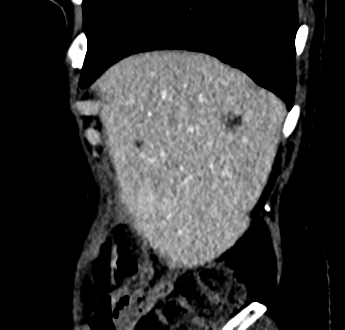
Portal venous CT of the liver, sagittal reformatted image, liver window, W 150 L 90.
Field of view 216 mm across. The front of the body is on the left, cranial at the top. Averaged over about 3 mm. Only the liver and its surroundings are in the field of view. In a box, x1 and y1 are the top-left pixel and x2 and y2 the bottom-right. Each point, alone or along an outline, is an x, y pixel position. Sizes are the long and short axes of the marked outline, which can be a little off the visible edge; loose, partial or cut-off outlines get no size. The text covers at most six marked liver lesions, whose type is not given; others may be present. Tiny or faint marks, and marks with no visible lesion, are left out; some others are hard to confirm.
Two focal liver lesions are marked on this plane. (1) Round poorly enhancing, hypoattenuating focal lesion, 12 x 11 mm, in the right liver lobe, toward the back, outline 229,114 239,115 241,117 242,122 238,129 228,130 223,124 223,118. (2) Hypoattenuating lesion, 5 mm, in the right hepatic lobe, outline 135,141 141,141 142,145 139,148 135,145. Lesion 2 is too small to characterize. Lesion 1 measures about 55 HU against about 100 HU in the liver around it.